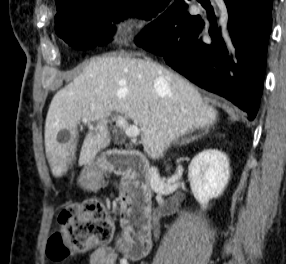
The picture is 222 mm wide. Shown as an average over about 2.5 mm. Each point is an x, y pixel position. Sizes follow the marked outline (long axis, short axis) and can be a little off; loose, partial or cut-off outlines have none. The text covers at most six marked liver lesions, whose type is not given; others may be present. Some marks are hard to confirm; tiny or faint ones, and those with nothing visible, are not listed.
CT of the upper abdomen, portal venous phase, sagittal reconstruction, soft-tissue window.
On this image: A round hypoattenuating lesion is seen in the liver; it measures about 1.2 x 1.1 cm on this plane. Its attenuation is about 15 HU; the adjacent liver is about 120 HU. It is well circumscribed. Location on the image: (63, 136).
Summary: Round hypoattenuating lesion, 1.2 cm, in the liver.